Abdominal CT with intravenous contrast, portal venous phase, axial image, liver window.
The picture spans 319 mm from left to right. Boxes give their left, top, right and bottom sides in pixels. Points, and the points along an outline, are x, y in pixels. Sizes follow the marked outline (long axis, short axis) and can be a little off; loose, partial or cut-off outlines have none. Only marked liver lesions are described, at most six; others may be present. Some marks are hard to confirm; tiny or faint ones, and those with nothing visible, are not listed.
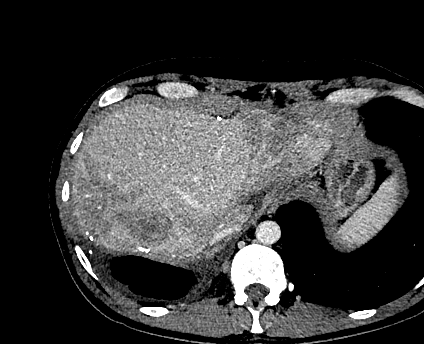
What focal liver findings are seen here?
A large mildly hypoattenuating mass lesion is seen in the right hepatic lobe.
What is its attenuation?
It measures about 65 HU against about 80 HU in the liver around it. It could be a cluster of lesions or two adjacent lesions that have merged.
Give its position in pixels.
Location on the image: (148, 227).